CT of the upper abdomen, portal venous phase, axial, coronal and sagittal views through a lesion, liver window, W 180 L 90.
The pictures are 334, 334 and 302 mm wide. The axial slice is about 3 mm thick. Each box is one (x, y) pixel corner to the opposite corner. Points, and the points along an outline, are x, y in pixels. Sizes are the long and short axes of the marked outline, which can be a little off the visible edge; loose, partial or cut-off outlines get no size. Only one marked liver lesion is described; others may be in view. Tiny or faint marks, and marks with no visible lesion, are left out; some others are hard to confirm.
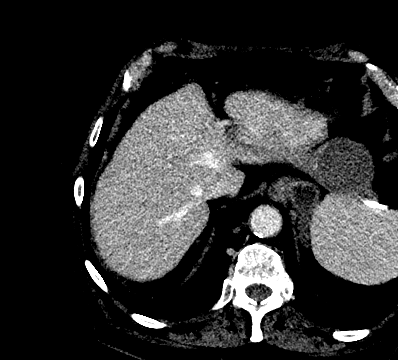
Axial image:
A hypoattenuating, poorly enhancing lesion is seen in the left liver lobe; it measures about 58 x 47 mm on this slice. It is hypoattenuating to the liver parenchyma by about 65 HU (45 versus 110 HU). Outline: 335,137 351,138 361,143 369,151 373,161 374,179 371,185 365,190 360,192 332,191 328,189 317,177 308,174 308,163 311,157 327,140.
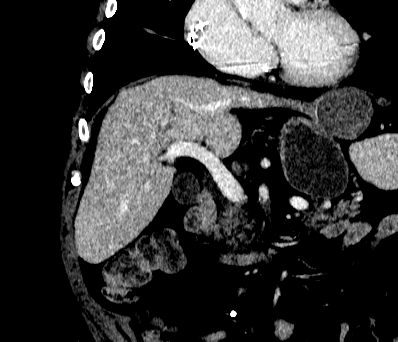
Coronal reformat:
57 x 43 mm. Its outline runs through 337,88 363,90 373,102 373,117 369,118 372,122 366,129 350,138 339,138 333,136 332,132 317,132 316,129 311,129 315,123 312,122 313,113 308,105 320,95.
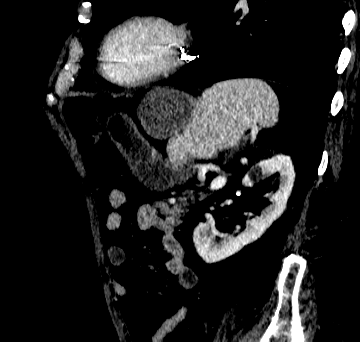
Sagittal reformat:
49 x 41 mm. Its outline runs through 156,88 172,88 191,95 189,101 193,112 190,119 184,122 185,126 177,132 170,132 167,138 155,138 152,132 144,129 146,125 142,124 138,117 137,105 142,104 144,95.
IMPRESSION: Hypoattenuating, poorly enhancing lesion in the left liver lobe.